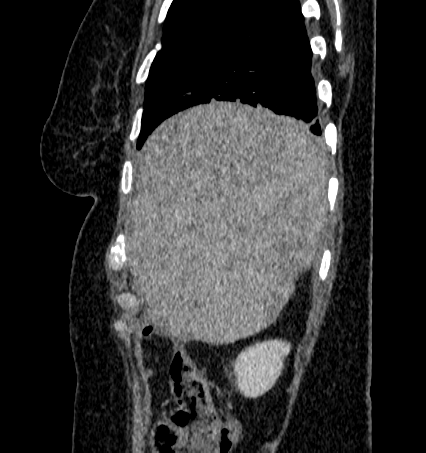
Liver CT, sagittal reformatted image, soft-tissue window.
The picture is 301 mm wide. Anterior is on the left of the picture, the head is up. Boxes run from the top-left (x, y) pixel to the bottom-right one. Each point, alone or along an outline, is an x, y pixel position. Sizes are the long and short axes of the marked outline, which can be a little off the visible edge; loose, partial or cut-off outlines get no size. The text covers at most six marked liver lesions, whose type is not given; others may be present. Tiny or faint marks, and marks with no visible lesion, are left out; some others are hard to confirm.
This plane shows three marked areas, which belong to two liver lesions. (1a) Hypoattenuating part, in the right lobe, posteriorly, at (287, 248). (1b) Hypoattenuating part, in the right hepatic lobe, posteriorly, at (277, 298). (2) Hypoattenuating focal lesion in the right liver lobe, at (234, 178). Part 1a is hypoattenuating to the liver parenchyma by about 25 HU (50 versus 75 HU). Its outline is notched, as when neighboring lesions touch.